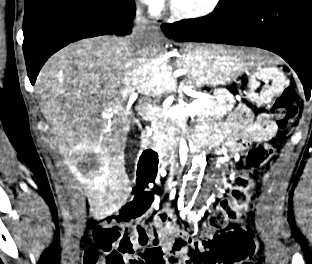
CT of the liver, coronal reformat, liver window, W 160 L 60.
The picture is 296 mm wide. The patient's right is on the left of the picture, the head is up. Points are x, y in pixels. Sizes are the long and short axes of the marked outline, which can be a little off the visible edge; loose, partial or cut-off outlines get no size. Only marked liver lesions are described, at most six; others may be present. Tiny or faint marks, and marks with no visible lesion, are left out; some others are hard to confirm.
Description: This plane shows a hypoattenuating focal lesion in the right lobe. Its attenuation is about 65 HU; the adjacent liver is about 100 HU. Position: (87, 163).
Summary: Hypoattenuating focal lesion in the right lobe.